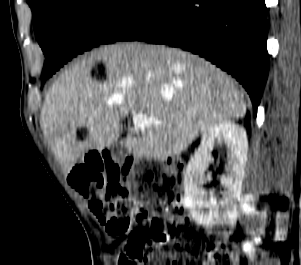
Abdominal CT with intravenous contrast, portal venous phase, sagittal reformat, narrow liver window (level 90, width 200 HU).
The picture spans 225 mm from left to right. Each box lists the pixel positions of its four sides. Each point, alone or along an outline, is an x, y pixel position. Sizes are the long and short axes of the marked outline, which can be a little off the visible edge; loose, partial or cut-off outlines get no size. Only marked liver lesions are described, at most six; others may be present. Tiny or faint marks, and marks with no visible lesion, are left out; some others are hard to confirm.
Findings: Two marked liver lesions are seen on this plane. (1) Round hypoattenuating lesion, 13 by 11 mm, in the liver, within left=92, top=64, right=105, bottom=79. (2) 12 by 10 mm round hypoattenuating focal lesion in the liver, within left=76, top=127, right=88, bottom=140. Lesion 1's attenuation is about -5 HU; the adjacent liver is about 105 HU. Its margin is well defined.
IMPRESSION: Two liver lesions, the largest 1.3 cm on this plane.